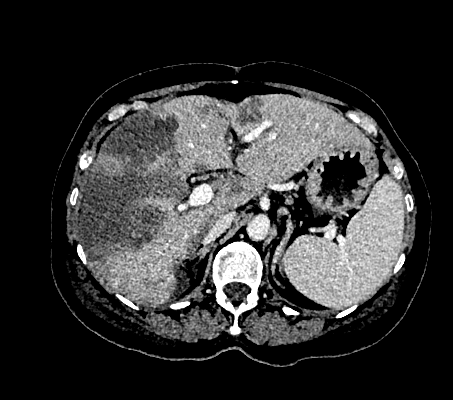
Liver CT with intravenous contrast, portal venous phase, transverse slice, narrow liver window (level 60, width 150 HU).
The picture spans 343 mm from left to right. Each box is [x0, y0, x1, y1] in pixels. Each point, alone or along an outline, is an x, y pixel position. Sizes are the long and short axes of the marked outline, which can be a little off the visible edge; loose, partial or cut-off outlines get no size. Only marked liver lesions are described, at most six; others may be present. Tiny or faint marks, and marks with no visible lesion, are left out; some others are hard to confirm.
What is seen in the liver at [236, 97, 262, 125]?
Poorly enhancing, hypoattenuating focal lesion in the left lobe, subcapsular, about 2.5 x 1.9 cm. It is hypoattenuating to the liver parenchyma by about 30 HU (50 versus 80 HU).
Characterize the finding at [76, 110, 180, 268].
Poorly enhancing, hypoattenuating lesion mostly in the right hepatic lobe, about 12.9 x 6.7 cm. Its attenuation is about 35 HU; the adjacent liver is about 75 HU.